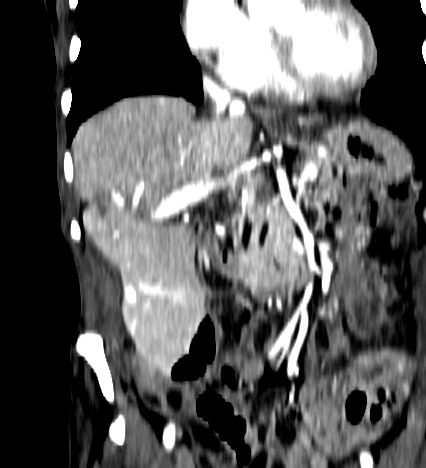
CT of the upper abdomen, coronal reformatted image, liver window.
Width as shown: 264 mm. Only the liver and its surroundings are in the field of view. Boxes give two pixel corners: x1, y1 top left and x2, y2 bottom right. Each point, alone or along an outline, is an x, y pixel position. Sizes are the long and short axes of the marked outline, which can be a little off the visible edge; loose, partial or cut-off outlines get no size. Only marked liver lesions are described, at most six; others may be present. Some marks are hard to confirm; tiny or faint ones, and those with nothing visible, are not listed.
{"findings": "This plane shows a hypoattenuating lesion in the liver.", "appearance": "It is hypoattenuating to the liver parenchyma by about 30 HU (90 versus 120 HU).", "position": "(102, 201).", "impression": "Hypoattenuating lesion in the liver on this plane."}